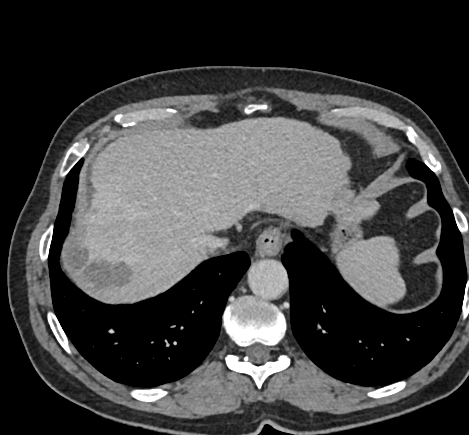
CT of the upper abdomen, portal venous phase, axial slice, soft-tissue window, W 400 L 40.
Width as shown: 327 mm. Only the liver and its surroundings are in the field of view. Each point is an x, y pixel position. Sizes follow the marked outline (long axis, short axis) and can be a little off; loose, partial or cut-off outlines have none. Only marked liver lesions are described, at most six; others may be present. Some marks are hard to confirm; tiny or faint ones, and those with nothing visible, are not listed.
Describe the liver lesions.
This slice shows a poorly enhancing, hypoattenuating lesion in the right lobe, about 50 x 22 mm overall.
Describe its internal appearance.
Its attenuation is about 40 HU; the adjacent liver is about 90 HU. It may consist of adjoining lesions.